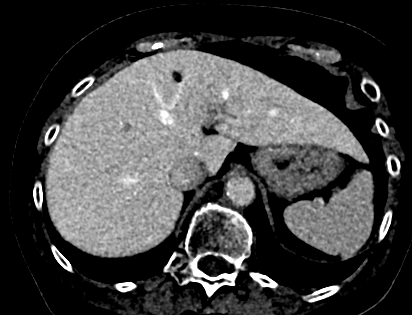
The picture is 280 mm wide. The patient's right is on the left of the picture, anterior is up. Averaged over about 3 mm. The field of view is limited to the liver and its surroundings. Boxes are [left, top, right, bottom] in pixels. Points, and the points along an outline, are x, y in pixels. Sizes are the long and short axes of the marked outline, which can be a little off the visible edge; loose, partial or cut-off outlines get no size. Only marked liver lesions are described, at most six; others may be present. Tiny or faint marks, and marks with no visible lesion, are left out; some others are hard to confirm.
Abdominal CT with intravenous contrast, portal venous phase, transverse slice, liver window, W 180 L 110.
On this image: There is a hypoattenuating lesion in the left liver lobe, measuring about 0.8 cm. At this size it is too small to characterize. Location on the image: [172, 71, 181, 81].
IMPRESSION: Hypoattenuating lesion in the left liver lobe, 8 mm on this slice.